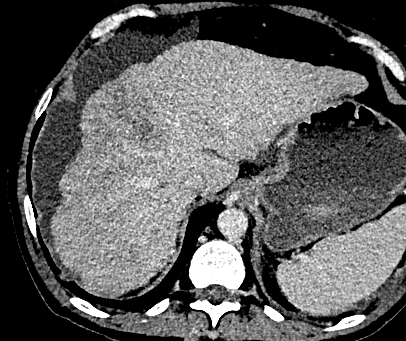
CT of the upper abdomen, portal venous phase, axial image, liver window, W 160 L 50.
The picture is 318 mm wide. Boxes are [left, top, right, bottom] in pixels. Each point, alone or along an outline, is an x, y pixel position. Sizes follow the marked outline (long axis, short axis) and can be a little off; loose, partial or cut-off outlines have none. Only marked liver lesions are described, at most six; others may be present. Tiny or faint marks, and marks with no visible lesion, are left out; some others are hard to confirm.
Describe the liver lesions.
Large heterogeneously enhancing lesion in the liver.
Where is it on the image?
Location on the image: (121, 116).